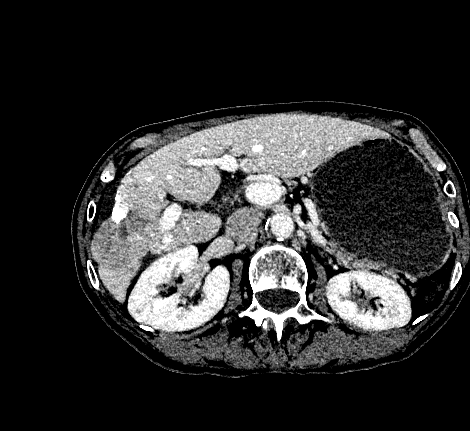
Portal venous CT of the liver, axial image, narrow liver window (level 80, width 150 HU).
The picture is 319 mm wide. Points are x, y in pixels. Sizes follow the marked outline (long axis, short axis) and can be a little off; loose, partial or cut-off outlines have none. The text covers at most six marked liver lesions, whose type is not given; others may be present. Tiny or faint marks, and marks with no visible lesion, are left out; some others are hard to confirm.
On this image: This slice shows a hypoattenuating lesion in the right hepatic lobe. It measures about 85 HU against about 110 HU in the liver around it. It contains markedly hyperattenuating material (over 500 HU). Position: (116, 241).
Summary: Hypoattenuating lesion in the right hepatic lobe on this slice.